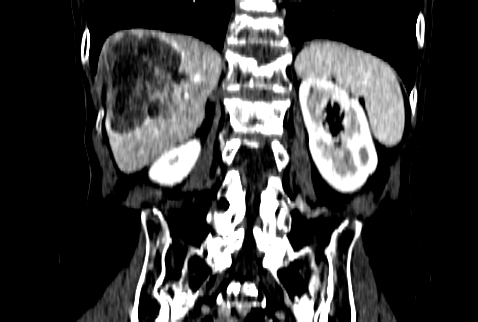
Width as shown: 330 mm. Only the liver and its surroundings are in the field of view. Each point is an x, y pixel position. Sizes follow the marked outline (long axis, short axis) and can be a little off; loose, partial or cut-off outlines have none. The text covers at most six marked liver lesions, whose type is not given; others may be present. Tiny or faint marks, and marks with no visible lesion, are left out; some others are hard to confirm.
Liver CT, coronal reformatted image, narrow liver window (level 120, width 200 HU).
This plane shows a hypoattenuating mass in the right hepatic lobe, subcapsular, about 7.2 x 5.9 cm. Its attenuation is about 60 HU; the adjacent liver is about 145 HU. Its attenuation is heterogeneous, from about 25 to 105 HU.